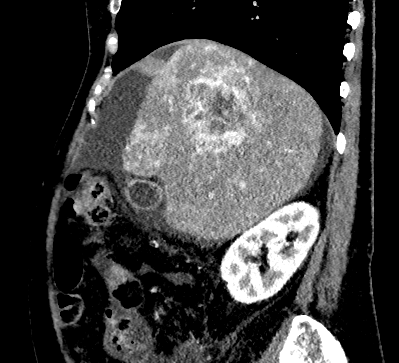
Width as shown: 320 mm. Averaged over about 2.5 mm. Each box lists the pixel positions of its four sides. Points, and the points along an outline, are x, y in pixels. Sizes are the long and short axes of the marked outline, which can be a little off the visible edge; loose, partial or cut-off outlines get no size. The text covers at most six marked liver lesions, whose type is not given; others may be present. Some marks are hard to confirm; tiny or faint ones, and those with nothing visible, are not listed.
CT of the upper abdomen, sagittal reformat, liver window.
One marked liver lesion appears as two separate parts on this plane. (1a) Large heterogeneous part mainly in the right lobe, at (217, 114). (1b) Faintly hypoattenuating part in the liver, at (190, 64). Part 1a is heterogeneous, ranging from about 30 to 130 HU. It could be a cluster of lesions or two adjacent lesions that have merged.